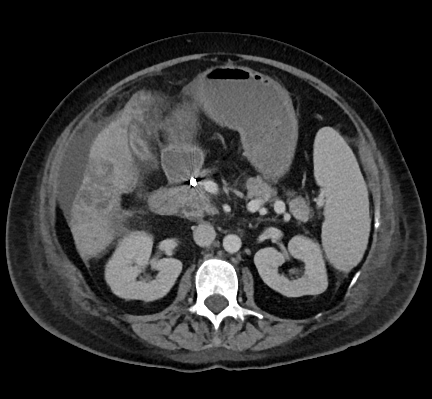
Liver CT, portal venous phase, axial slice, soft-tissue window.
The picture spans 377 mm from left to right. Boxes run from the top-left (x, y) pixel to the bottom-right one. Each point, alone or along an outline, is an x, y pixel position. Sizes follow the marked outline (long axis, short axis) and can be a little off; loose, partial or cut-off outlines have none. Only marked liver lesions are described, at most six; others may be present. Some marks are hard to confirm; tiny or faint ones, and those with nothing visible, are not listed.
There is a large hypoattenuating lesion in the right hepatic lobe. This slice passes near its lower end. Its attenuation is about 50 HU; the adjacent liver is about 70 HU. Location on the image: (99, 195).